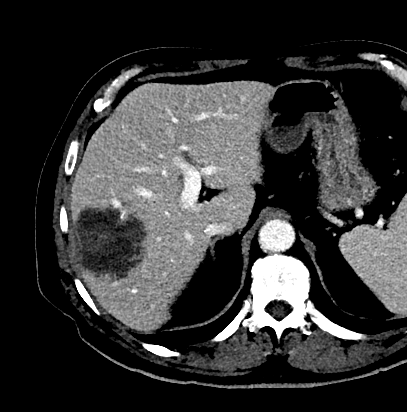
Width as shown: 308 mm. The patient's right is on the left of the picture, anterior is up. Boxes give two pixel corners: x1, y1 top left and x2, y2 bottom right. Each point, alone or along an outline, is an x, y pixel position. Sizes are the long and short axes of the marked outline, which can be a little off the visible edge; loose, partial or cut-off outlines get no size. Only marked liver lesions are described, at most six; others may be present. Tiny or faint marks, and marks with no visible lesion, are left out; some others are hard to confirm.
CT abdomen with intravenous contrast, portal venous phase, transverse slice, liver window.
A round hypoattenuating mass lesion is seen in the right lobe; it measures about 6.0 x 5.7 cm on this slice. Its attenuation is about 30 HU; the adjacent liver is about 85 HU. Its bounding box is x1=72 y1=207 x2=145 y2=277.